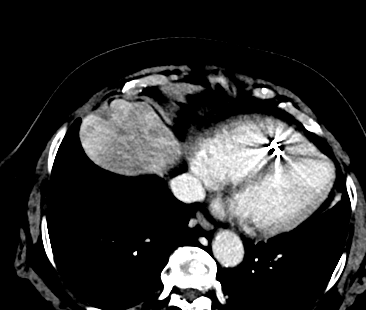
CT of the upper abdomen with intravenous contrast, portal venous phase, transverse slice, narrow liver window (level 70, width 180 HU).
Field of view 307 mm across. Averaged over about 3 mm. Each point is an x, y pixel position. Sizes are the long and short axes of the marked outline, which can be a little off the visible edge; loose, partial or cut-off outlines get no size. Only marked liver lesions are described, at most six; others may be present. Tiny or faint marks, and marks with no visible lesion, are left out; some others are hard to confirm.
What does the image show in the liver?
Ovoid poorly enhancing, hypoattenuating lesion in the liver, about 1.0 x 0.7 cm.
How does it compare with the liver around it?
It is hypoattenuating to the liver parenchyma by about 30 HU (55 versus 85 HU).
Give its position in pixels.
Position: (120, 131).